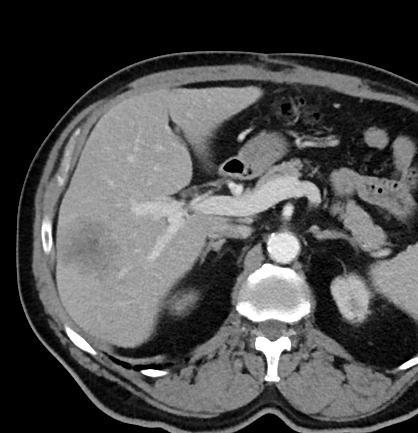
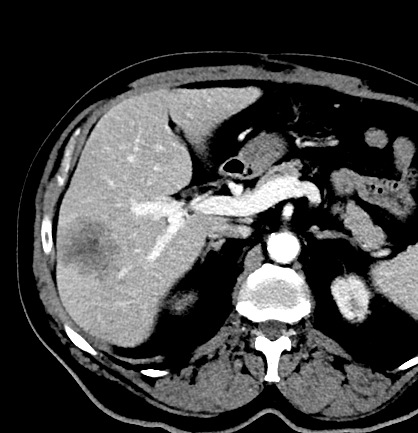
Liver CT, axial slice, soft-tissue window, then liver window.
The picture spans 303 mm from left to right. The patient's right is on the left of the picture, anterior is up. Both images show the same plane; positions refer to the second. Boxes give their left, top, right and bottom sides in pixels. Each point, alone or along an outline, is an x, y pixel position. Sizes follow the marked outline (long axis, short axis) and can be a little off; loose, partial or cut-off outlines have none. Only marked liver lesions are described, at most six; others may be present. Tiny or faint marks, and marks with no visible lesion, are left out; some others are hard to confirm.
On this image: Rounded hypoattenuating lesion in the right hepatic lobe, about 48 by 41 mm. It is hypoattenuating to the liver parenchyma by about 30 HU (65 versus 95 HU). It lies within left=59, top=218, right=119, bottom=279.
Summary: Rounded hypoattenuating lesion in the right hepatic lobe, 4.8 cm on this slice.